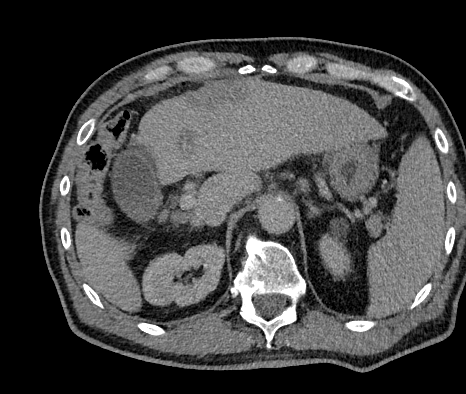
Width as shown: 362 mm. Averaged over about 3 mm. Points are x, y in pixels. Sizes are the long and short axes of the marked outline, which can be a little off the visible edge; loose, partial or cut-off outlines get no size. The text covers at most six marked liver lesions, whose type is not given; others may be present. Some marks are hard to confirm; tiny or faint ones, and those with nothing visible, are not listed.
CT of the liver, axial image, soft-tissue window, W 360 L 60.
FINDINGS: This slice shows two marked areas that join into one lesion outside it. (1a) Hypoattenuating part mostly in the left hepatic lobe, at (231, 89). It is larger on the slices above. (1b) Ovoid hypoattenuating part in the liver, at (187, 137). It is larger on the slices above. Part 1a is hypoattenuating to the liver parenchyma by about 20 HU (50 versus 70 HU).